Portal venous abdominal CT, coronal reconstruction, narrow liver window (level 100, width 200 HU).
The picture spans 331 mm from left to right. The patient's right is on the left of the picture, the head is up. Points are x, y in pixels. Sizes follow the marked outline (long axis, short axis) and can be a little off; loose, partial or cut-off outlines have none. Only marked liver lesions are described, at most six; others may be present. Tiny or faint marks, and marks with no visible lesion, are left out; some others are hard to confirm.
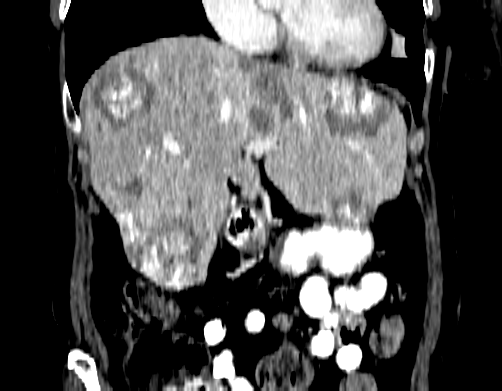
Five marked liver lesions are seen on this plane. (1) Large lobulated lesion with heterogeneous enhancement in the liver, subcapsular, at (166, 246). (2) 47 by 42 mm lesion with heterogeneous enhancement in the left hepatic lobe, at (354, 107). (3) Lesion with heterogeneous contrast enhancement, 46 by 41 mm, mostly in the right hepatic lobe, at (121, 94). (4) Lobulated hypoattenuating mass in the left liver lobe, 54 by 30 mm overall, at (272, 103). (5) Heterogeneously enhancing lesion, 26 by 23 mm, in the left liver lobe, at (353, 210). Lesion 1 ranges from about 85 to 185 HU. Its outline is notched, as when neighboring lesions touch.